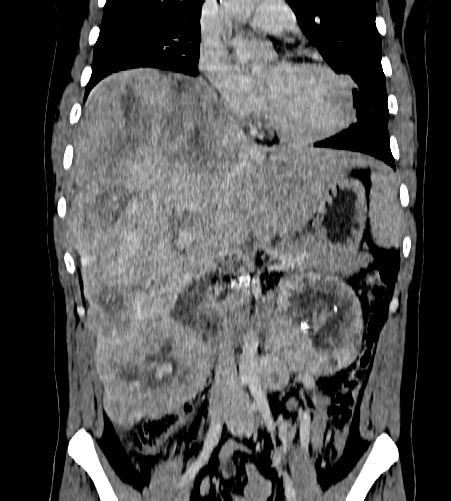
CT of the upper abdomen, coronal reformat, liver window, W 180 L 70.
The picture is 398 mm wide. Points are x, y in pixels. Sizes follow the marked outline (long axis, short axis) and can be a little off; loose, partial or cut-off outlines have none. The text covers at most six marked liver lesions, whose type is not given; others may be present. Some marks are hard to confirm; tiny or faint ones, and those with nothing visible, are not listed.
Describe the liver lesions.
This plane shows at least three marked liver lesions. (1) Large lobulated slightly hypoattenuating mass, mostly in the right hepatic lobe, subcapsular, at (196, 130). (2) Large lesion in the right hepatic lobe, at (157, 370). (3) Hypoattenuating lesion, 5.0 x 3.8 cm, in the right lobe, at (112, 315).
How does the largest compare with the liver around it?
Lesion 1 measures about 70 HU against about 80 HU in the liver around it. It may consist of adjoining lesions.